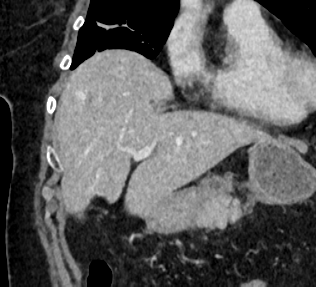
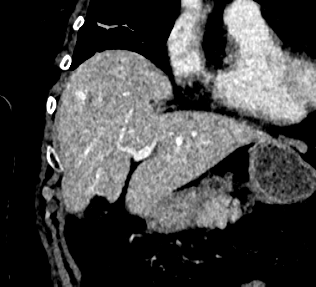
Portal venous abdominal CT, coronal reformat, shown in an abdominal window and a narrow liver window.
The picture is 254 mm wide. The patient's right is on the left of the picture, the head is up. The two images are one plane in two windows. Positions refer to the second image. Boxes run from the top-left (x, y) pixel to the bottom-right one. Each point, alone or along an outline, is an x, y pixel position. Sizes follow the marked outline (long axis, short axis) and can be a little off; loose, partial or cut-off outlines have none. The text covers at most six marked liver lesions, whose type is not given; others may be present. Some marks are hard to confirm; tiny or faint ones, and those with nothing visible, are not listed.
On this image: This plane shows a hyperattenuating lesion in the right lobe, about 10 x 8 mm. It measures about 155 HU against about 100 HU in the liver around it. It lies within (75, 92) to (86, 99).
Summary: Hyperattenuating lesion in the right lobe, up to 1.0 cm here.